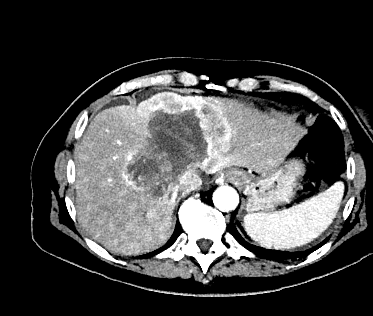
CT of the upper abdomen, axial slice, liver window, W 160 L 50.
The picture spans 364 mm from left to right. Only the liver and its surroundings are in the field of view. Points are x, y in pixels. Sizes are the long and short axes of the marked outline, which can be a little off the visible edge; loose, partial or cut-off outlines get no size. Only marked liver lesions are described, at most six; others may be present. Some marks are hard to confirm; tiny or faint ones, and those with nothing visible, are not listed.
Large heterogeneous mass in the liver. Its attenuation is heterogeneous, from about 20 to 120 HU. It may consist of adjoining lesions. It lies at (183, 132).